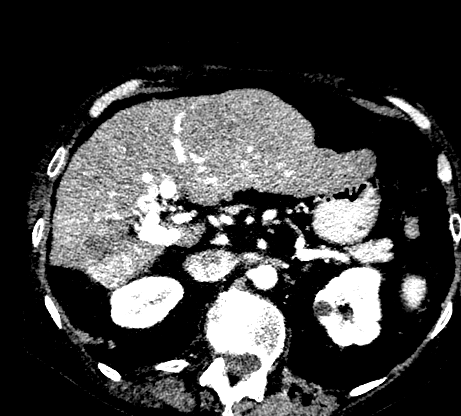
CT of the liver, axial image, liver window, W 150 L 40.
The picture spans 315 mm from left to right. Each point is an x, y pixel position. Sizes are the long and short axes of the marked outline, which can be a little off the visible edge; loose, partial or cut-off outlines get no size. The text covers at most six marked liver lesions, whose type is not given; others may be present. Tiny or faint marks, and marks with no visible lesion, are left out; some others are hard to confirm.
On this image: This slice shows an ovoid hyperattenuating mass lesion in the right lobe, posteriorly, subcapsular, about 3.4 x 2.0 cm. Its attenuation is about 90 HU; the adjacent liver is about 50 HU.
IMPRESSION: Ovoid hyperattenuating mass lesion, 3.4 cm, in the right lobe.